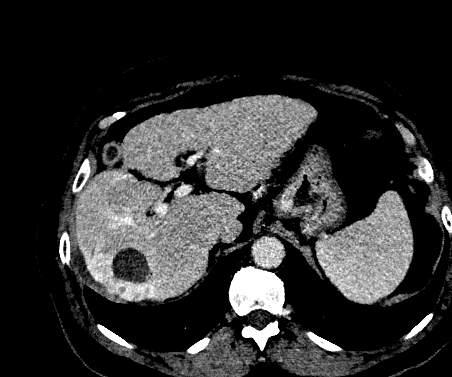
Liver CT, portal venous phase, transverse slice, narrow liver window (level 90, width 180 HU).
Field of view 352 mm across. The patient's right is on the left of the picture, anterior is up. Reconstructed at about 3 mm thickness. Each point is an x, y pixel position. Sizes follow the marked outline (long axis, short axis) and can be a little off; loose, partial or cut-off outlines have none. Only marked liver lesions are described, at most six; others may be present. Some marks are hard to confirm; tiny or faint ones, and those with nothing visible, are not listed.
Findings: Two focal liver lesions are marked on this slice. (1) 31 x 27 mm round hypoattenuating mass lesion in the right lobe, posteriorly, at (138, 272). (2) Mildly hypoattenuating lesion in the right hepatic lobe, at (120, 196). Lesion 1 measures about 30 HU against about 115 HU in the liver around it. It is well defined.
Conclusion: Multiple liver lesions in the right lobe.